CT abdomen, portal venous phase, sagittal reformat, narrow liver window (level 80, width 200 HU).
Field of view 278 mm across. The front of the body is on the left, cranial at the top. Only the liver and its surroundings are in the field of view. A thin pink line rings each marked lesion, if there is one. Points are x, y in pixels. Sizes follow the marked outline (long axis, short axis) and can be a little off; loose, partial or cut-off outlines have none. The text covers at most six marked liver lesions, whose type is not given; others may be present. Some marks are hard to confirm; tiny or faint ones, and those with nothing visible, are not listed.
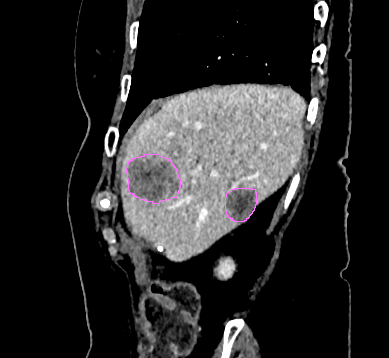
FINDINGS: Two marked liver lesions are seen on this plane. (1) Hypoattenuating mass, 41 by 34 mm, in the right lobe, at (152, 178). (2) 26 by 22 mm rounded poorly enhancing, hypoattenuating lesion in the right hepatic lobe, subcapsular, at (240, 203). Lesion 1 measures about 70 HU against about 105 HU in the liver around it.
Summary: Two liver lesions in the right lobe, the largest 4.1 cm on this plane.